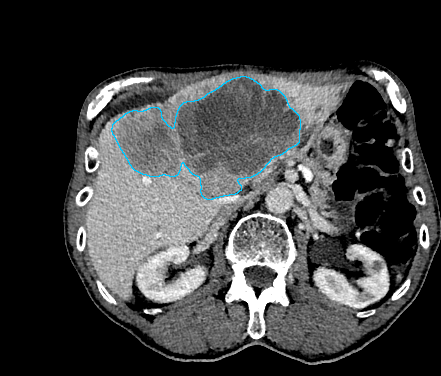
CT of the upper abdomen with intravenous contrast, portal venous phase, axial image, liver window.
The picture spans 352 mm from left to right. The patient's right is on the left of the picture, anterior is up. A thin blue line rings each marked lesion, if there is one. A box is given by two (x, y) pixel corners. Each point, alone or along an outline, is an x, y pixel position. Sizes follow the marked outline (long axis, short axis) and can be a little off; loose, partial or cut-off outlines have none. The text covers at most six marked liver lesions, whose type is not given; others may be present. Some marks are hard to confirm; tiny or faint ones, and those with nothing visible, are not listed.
This slice shows a lobulated hypoattenuating, poorly enhancing mass lesion in the liver, about 15.0 x 9.0 cm overall. It measures about 50 HU against about 95 HU in the liver around it. It could be a cluster of lesions or two adjacent lesions that have merged.